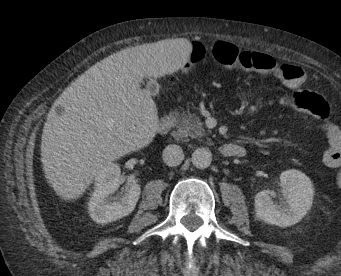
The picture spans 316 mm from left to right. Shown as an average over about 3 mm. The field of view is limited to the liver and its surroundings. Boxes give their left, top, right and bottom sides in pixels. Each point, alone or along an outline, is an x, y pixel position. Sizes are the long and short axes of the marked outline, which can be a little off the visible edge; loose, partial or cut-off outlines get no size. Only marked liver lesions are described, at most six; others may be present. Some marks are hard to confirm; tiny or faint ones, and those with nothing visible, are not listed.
Liver CT, transverse slice, abdominal window (level 50, width 400 HU).
- Findings: There is a round hypoattenuating lesion in the right lobe, measuring about 10 by 10 mm.
- Appearance: It is hypoattenuating to the liver parenchyma by about 55 HU (15 versus 70 HU). It is well circumscribed.
- Position: left=54, top=105, right=64, bottom=115.
- Impression: Round hypoattenuating lesion in the right lobe, up to 1.0 cm here.